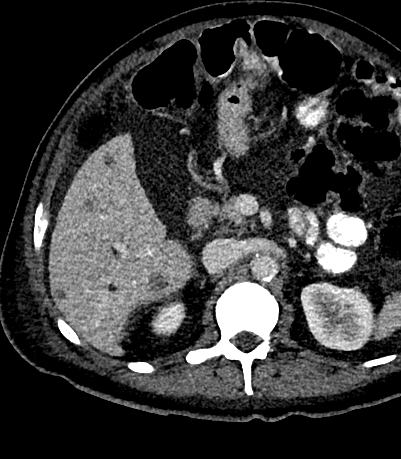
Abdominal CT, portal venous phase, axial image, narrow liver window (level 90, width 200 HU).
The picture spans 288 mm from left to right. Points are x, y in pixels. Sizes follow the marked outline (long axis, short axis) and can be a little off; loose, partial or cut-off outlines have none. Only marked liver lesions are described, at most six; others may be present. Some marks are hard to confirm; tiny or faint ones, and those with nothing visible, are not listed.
On this image: Five focal liver lesions are marked on this slice. (1) 1.3 x 1.2 cm round hypoattenuating focal lesion in the right liver lobe, at (158, 281). (2) Hypoattenuating lesion, 0.8 cm, in the right hepatic lobe, toward the front, at (108, 160). (3) 0.8 cm hypoattenuating lesion in the right lobe, posteriorly, at (60, 294). (4) Hypoattenuating focal lesion, 0.8 x 0.6 cm, in the right lobe, at (88, 204). (5) 0.6 cm hypoattenuating focal lesion in the right lobe, at (111, 287). At this size, lesions 3 and 5 are too small to characterize. Lesion 1's attenuation is about 65 HU; the adjacent liver is about 100 HU.
Summary: Five liver lesions in the right lobe, the largest 1.3 cm on this slice. All are hypoattenuating to the liver.